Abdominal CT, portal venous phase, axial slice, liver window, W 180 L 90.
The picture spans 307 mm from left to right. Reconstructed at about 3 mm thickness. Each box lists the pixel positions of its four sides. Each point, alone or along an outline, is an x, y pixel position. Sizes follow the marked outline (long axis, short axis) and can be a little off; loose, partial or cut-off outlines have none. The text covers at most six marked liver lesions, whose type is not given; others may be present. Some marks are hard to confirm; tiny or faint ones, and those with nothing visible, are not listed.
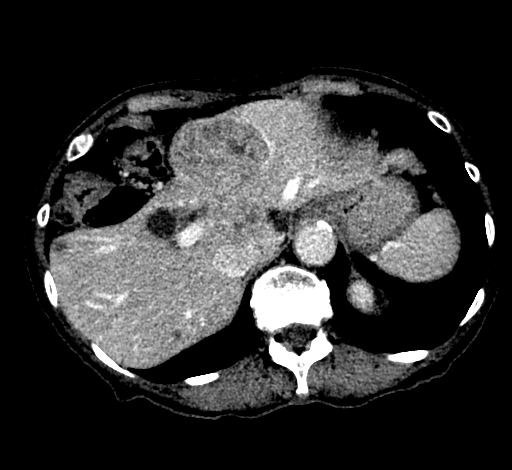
- Findings: This slice shows at least three marked liver lesions. (1) 56 x 41 mm ovoid hypoattenuating lesion in the liver, within left=174, top=117, right=267, bottom=185. (2) Hypoattenuating focal lesion, in the liver, at (275, 217). (3) Hypoattenuating lesion, 8 mm, in the right liver lobe, within left=54, top=241, right=66, bottom=252. At this size, lesion 3 is too small to characterize.
- Appearance: Lesion 1 measures about 90 HU against about 110 HU in the liver around it.
- Impression: Multiple liver lesions, up to 5.6 cm here. All are hypoattenuating to the liver.